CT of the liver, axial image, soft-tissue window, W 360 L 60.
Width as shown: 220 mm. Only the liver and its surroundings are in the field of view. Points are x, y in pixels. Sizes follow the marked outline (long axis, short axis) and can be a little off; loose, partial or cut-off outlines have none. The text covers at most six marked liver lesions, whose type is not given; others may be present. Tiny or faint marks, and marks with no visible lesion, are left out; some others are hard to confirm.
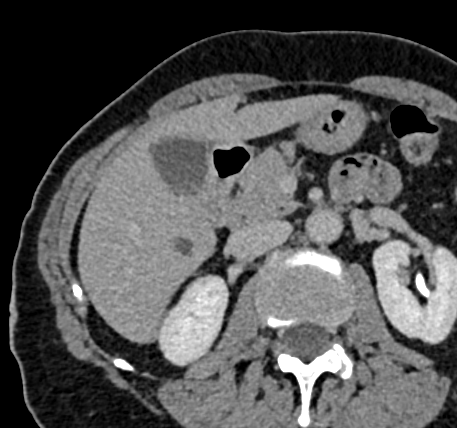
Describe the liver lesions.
A hypoattenuating lesion is seen in the right liver lobe; it measures about 1.1 x 0.8 cm on this slice.
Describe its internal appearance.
It is hypoattenuating to the liver parenchyma by about 75 HU (15 versus 90 HU). Its margin is well defined.
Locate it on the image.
Location on the image: (182, 245).